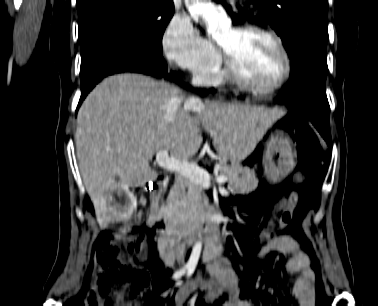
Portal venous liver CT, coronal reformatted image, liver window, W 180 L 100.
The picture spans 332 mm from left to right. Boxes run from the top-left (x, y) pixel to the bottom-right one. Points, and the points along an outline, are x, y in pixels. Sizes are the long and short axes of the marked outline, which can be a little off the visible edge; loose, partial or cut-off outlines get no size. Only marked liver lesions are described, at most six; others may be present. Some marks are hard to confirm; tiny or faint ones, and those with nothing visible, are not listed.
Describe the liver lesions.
There is a hypoattenuating lesion in the right lobe.
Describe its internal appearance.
It measures about 90 HU against about 110 HU in the liver around it. It shows heterogeneous contrast enhancement, from about 50 to 115 HU.
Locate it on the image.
Position: (119, 205).